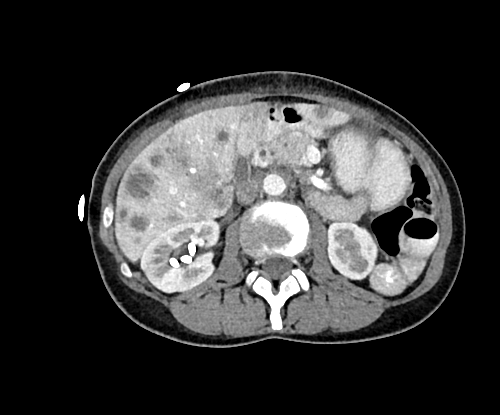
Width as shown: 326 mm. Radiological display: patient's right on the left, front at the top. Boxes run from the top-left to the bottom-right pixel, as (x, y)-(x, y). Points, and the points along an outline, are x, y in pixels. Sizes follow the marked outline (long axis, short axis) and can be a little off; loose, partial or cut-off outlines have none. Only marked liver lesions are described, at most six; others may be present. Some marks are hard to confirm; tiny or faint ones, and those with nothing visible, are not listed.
CT of the upper abdomen with intravenous contrast, portal venous phase, axial slice, abdominal window (level 50, width 350 HU).
On this image: There are seven marked areas on this slice; they are parts of six liver lesions. (1a) Hypoattenuating part mostly in the right hepatic lobe, at (206, 182). (1b) 23 by 22 mm hypoattenuating part in the right liver lobe, outline (135, 166) (146, 168) (152, 171) (156, 176) (155, 190) (145, 199) (133, 198) (128, 195) (124, 189) (126, 177) (129, 171). (2) 12 by 10 mm poorly enhancing, hypoattenuating lesion in the right hepatic lobe, outline (135, 215) (140, 215) (147, 219) (148, 224) (143, 230) (136, 230) (130, 225) (130, 220). (3) 9 mm hypoattenuating lesion in the left lobe, outline (319, 107) (325, 107) (328, 111) (327, 116) (323, 119) (316, 116) (316, 110). (4) Hypoattenuating lesion, 8 mm, in the liver, outline (221, 130) (226, 131) (228, 134) (228, 138) (225, 141) (220, 141) (217, 138) (217, 134). (5) Hypoattenuating lesion in the right liver lobe, at (173, 218). This slice passes near its upper end. At this size, lesions 3 and 4 are too small to characterize. Part 1a measures about 100 HU against about 140 HU in the liver around it. It shows heterogeneous contrast enhancement, from about 60 to 130 HU. It could be a cluster of lesions or two adjacent lesions that have merged.
Impression: Multiple liver lesions in both lobes. All are hypoattenuating to the liver.